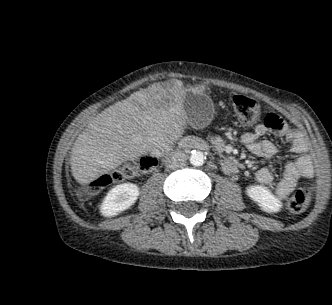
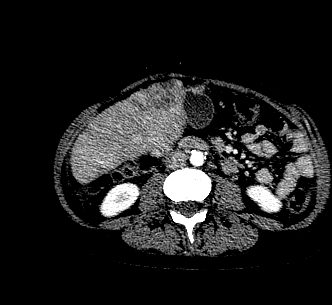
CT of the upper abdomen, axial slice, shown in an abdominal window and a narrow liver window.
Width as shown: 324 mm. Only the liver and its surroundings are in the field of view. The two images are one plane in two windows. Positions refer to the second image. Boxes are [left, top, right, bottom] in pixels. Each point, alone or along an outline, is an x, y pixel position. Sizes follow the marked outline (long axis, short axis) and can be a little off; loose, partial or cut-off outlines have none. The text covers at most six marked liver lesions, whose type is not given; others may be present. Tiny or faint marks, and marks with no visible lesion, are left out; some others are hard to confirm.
Lobulated hypoattenuating mass lesion in the liver, about 44 by 24 mm overall. It is hypoattenuating to the liver parenchyma by about 20 HU (65 versus 85 HU). It may consist of adjoining lesions. It lies within [132, 83, 176, 110].